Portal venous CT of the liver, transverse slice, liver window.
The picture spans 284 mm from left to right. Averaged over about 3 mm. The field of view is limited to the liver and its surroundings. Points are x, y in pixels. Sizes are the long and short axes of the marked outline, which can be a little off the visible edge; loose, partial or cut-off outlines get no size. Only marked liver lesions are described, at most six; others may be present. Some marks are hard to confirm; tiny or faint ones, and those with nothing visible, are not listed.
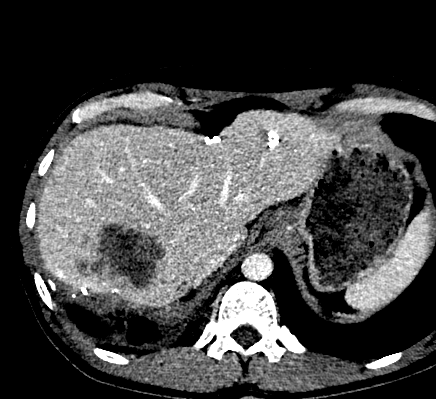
There is a hypoattenuating mass lesion in the right hepatic lobe, posteriorly, measuring about 5.8 x 4.1 cm. Its attenuation is about 50 HU; the adjacent liver is about 115 HU. It enhances only in part, measuring from about 25 to 95 HU.